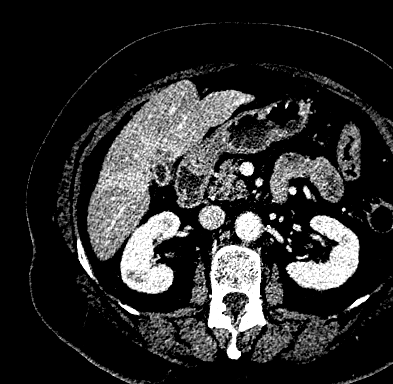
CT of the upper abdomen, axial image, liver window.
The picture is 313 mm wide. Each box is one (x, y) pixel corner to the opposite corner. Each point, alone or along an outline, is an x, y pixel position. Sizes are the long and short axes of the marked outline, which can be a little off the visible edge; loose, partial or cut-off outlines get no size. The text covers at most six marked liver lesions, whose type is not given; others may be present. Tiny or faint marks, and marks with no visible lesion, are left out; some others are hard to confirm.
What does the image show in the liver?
This slice shows a hypoattenuating lesion in the liver. It is larger on the slices above.
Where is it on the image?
Location on the image: (162, 157).